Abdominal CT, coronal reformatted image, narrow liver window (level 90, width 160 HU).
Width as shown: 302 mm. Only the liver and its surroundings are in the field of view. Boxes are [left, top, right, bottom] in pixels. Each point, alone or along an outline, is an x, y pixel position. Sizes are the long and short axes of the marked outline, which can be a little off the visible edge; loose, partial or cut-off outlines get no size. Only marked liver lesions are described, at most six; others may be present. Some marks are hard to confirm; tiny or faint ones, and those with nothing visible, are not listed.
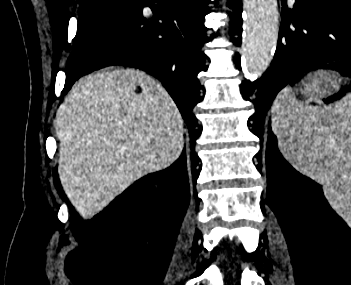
On this image: A hypoattenuating focal lesion is seen in the right lobe; it measures about 0.8 x 0.6 cm on this plane. It is too small to characterize. Its edge follows 137,85 141,87 141,92 139,93 135,92 135,87.
IMPRESSION: Hypoattenuating focal lesion, 8 mm, in the right lobe.